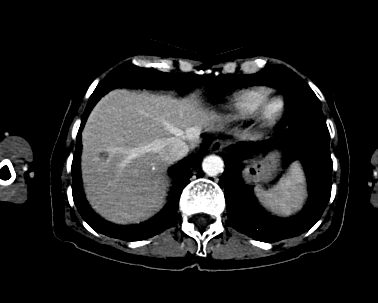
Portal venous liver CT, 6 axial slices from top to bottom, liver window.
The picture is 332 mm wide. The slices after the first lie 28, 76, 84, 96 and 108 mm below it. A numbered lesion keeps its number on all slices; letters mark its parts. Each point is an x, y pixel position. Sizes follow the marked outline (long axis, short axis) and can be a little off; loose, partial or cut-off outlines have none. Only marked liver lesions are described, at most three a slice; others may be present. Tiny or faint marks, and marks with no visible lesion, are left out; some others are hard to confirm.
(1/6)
(1) There is a hypoattenuating lesion in the right hepatic lobe, measuring about 1.0 x 0.8 cm. It measures about 75 HU against about 105 HU in the liver around it. Location on the image: (103, 155).
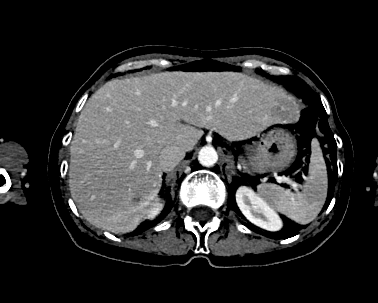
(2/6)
(2) There is a faintly hypoattenuating lesion in the left lobe. Its attenuation is about 95 HU; the adjacent liver is about 105 HU. Position: (282, 110).
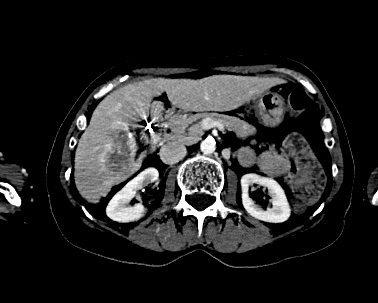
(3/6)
(3) Oval hypoattenuating lesion in the right hepatic lobe, about 4.4 x 2.6 cm. It is hypoattenuating to the liver parenchyma by about 20 HU (90 versus 110 HU).
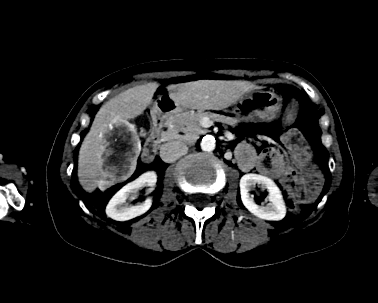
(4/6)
(3) Ovoid hypoattenuating, poorly enhancing mass in the right lobe, about 4.8 x 2.8 cm. It is hypoattenuating to the liver parenchyma by about 55 HU (55 versus 110 HU).
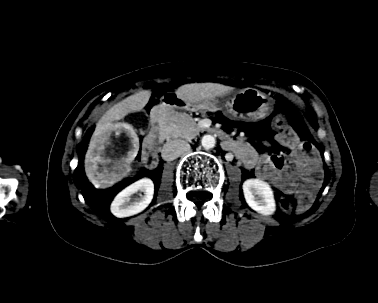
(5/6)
(3) This slice shows a hypoattenuating lesion in the right lobe, about 4.9 x 3.8 cm. It measures about 80 HU against about 110 HU in the liver around it. It enhances only in part, measuring from about 25 to 115 HU.
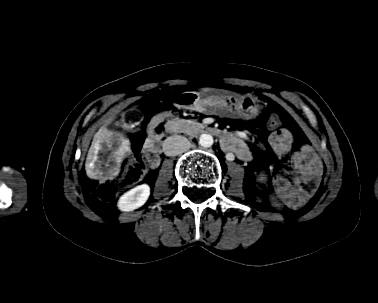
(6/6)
(3) Hypoattenuating lesion in the right hepatic lobe, subcapsular, about 4.3 x 2.9 cm. It measures about 85 HU against about 110 HU in the liver around it. It shows heterogeneous contrast enhancement, from about 55 to 130 HU.
Conclusion: These slices show three marked liver lesions in both lobes. The largest has a longest axial diameter of 50 mm over all slices, spans 46 mm from top to bottom and holds about 42 mL.